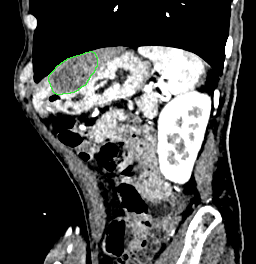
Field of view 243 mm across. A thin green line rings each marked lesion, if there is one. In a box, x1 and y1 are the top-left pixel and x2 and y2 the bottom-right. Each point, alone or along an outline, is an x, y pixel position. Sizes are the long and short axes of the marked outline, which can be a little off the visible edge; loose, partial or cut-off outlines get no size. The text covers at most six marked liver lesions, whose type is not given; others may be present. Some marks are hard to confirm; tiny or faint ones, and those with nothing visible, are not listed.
Abdominal CT, sagittal reformat, liver window, W 160 L 60.
This plane shows an ovoid hypoattenuating lesion in the left lobe, about 52 by 29 mm. Its attenuation is about 60 HU; the adjacent liver is about 85 HU.